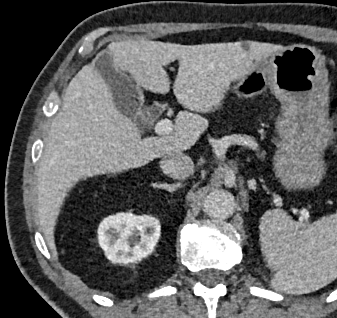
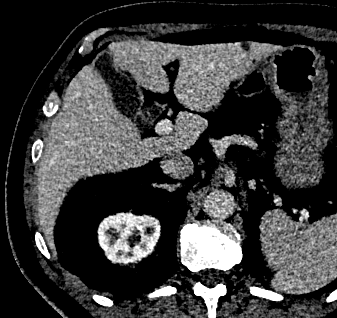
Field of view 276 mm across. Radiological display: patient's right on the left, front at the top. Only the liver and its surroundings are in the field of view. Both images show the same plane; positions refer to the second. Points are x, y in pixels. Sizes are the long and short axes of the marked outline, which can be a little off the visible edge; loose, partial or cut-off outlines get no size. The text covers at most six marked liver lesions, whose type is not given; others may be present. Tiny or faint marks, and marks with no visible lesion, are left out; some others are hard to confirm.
Abdominal CT with intravenous contrast, portal venous phase, axial slice, shown in an abdominal window and a narrow liver window.
{"findings": "This slice shows a hypoattenuating focal lesion in the left liver lobe, subcapsular, about 8 mm.", "position": "It lies at (245, 45).", "impression": "Hypoattenuating focal lesion, 8 mm, in the left liver lobe."}